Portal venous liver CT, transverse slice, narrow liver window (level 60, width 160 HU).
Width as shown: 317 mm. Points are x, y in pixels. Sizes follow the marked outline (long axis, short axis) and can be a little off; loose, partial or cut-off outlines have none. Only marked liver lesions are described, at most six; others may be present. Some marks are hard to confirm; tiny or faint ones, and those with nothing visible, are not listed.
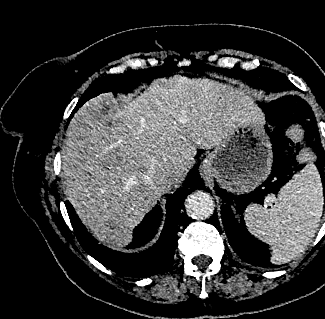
At least two marked liver lesions are seen on this slice. (1) Slightly hypoattenuating lesion, mostly in the right hepatic lobe, at (106, 112). (2) Slightly hypoattenuating lesion, in the right liver lobe, at (113, 160). Lesion 1 is hypoattenuating to the liver parenchyma by about 15 HU (55 versus 70 HU).